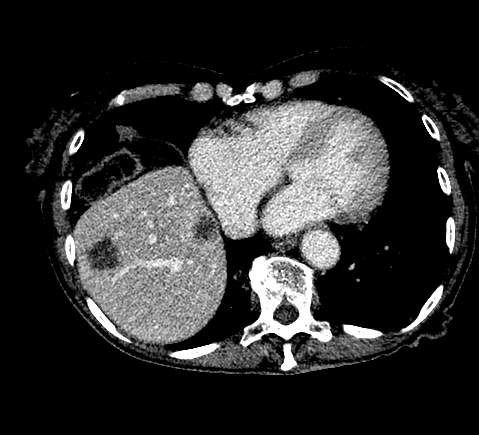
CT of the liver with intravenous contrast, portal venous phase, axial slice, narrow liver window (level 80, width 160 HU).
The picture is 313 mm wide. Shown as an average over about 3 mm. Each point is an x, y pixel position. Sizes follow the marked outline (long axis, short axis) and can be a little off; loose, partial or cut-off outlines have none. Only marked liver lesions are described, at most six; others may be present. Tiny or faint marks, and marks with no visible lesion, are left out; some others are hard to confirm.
Two marked liver lesions are seen on this slice. (1) Hypoattenuating focal lesion, 2.4 x 2.3 cm, in the right lobe, at (102, 255). (2) Rounded poorly enhancing, hypoattenuating lesion, 1.8 x 1.6 cm, in the right hepatic lobe, at (206, 228). Lesion 1 is hypoattenuating to the liver parenchyma by about 60 HU (35 versus 95 HU). It is well circumscribed.